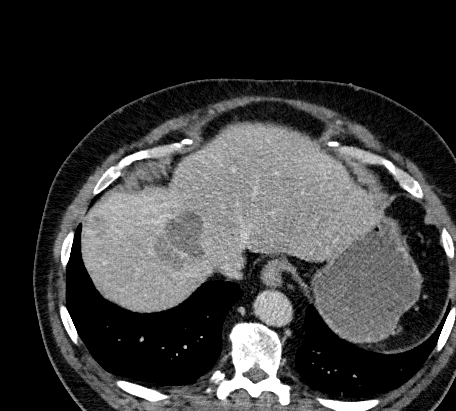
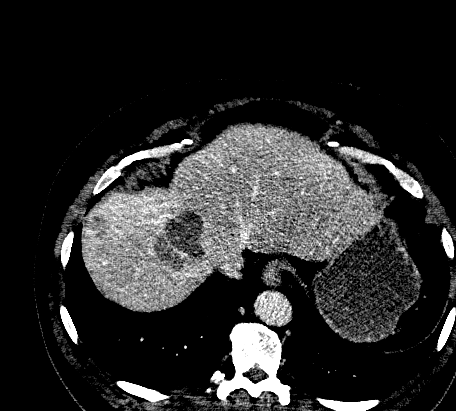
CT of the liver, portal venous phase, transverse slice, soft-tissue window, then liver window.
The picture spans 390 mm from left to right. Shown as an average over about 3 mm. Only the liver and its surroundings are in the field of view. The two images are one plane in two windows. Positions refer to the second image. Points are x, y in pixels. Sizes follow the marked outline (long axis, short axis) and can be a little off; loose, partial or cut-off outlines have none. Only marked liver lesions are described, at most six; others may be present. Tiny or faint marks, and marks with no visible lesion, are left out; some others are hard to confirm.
This slice shows two marked liver lesions. (1) Poorly enhancing, hypoattenuating lesion, 52 by 43 mm, in the liver, at (180, 243). (2) 17 by 11 mm hypoattenuating focal lesion in the right liver lobe, at (99, 225). Lesion 1 is hypoattenuating to the liver parenchyma by about 45 HU (50 versus 95 HU).